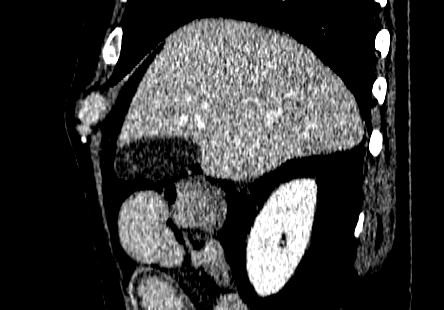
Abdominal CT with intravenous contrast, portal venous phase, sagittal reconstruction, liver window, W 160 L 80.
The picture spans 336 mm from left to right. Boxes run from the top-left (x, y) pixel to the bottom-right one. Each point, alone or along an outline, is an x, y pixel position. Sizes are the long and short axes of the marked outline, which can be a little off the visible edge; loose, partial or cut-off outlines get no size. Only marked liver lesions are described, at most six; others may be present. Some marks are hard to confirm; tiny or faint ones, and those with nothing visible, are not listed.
There is a hypoattenuating focal lesion in the right lobe, subcapsular. It is hypoattenuating to the liver parenchyma by about 20 HU (75 versus 95 HU). It lies at (312, 146).